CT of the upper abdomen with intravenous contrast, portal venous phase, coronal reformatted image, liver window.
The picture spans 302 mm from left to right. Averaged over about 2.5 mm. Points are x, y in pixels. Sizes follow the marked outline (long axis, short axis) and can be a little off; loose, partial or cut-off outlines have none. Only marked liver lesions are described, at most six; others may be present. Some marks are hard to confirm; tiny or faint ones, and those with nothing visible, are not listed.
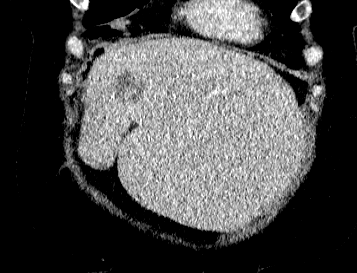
- Findings: There is a rounded hypoattenuating lesion in the liver, measuring about 29 x 27 mm.
- Appearance: It is hypoattenuating to the liver parenchyma by about 30 HU (65 versus 95 HU).
- Impression: Rounded hypoattenuating lesion, 2.9 cm, in the liver.